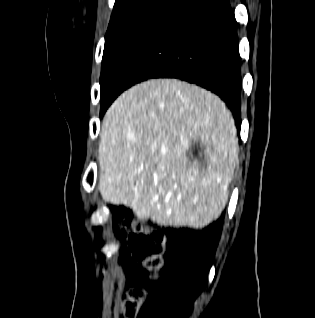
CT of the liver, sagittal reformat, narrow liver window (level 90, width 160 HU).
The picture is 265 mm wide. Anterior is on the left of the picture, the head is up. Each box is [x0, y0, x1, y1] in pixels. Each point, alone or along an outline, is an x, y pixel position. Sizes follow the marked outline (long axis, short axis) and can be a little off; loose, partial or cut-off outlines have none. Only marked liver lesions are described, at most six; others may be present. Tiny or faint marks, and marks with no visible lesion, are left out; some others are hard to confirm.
- Findings: Ovoid hypoattenuating lesion in the right hepatic lobe, posteriorly, about 27 x 18 mm.
- Appearance: It measures about 75 HU against about 120 HU in the liver around it.
- Position: [184, 138, 207, 168].
- Impression: Ovoid hypoattenuating lesion, 2.7 cm, in the right hepatic lobe.